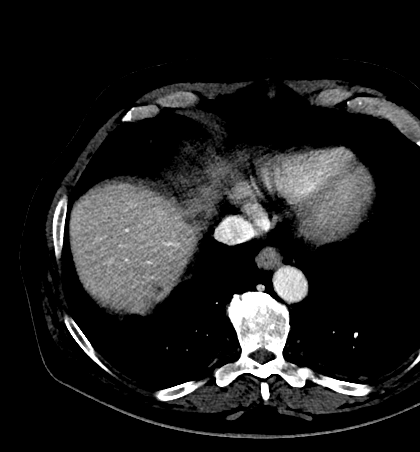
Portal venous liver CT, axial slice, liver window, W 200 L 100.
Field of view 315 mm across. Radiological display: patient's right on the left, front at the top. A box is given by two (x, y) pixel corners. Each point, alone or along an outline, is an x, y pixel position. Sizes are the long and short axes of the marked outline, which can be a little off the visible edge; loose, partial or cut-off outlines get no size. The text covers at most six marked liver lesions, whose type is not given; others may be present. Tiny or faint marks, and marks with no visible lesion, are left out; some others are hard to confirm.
- Findings: Two focal liver lesions are marked on this slice. (1) Hypoattenuating lesion in the liver, at (200, 216). (2) Hypoattenuating focal lesion, 0.4 cm, in the right lobe, within (156, 287)-(160, 290). Lesion 2 is too small to characterize.
- Impression: Multiple liver lesions.